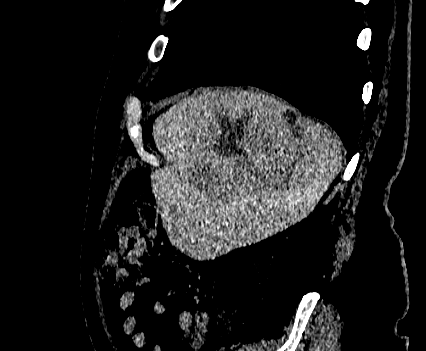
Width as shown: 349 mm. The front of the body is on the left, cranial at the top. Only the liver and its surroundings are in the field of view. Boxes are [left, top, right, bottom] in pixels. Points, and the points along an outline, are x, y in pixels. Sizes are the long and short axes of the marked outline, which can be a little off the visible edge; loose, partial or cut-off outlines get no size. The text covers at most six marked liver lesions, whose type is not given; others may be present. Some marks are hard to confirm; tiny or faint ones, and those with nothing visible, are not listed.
CT of the upper abdomen with intravenous contrast, portal venous phase, sagittal reformat, liver window.
{"findings": "Large hypoattenuating lesion in the right liver lobe.", "appearance": "Its attenuation is about 70 HU; the adjacent liver is about 90 HU. It enhances only in part, measuring from about 25 to 95 HU.", "position": "(244, 146).", "impression": "Large hypoattenuating lesion in the right liver lobe on this plane."}